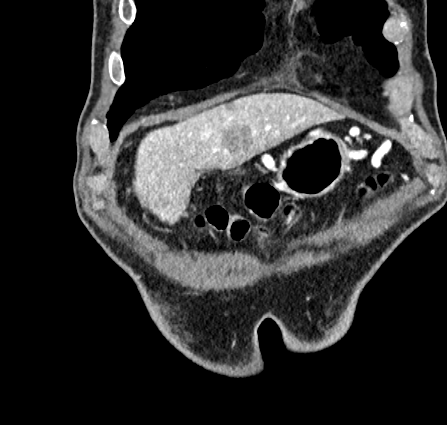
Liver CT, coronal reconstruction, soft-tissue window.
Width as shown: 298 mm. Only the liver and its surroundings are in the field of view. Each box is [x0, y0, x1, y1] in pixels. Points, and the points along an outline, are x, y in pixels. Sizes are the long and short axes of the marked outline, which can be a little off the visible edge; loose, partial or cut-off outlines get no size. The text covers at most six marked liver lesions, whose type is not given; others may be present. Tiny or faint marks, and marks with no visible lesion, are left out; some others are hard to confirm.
- Findings: This plane shows a round hypoattenuating focal lesion in the left lobe, about 22 by 22 mm.
- Appearance: It measures about 85 HU against about 145 HU in the liver around it. It is well circumscribed.
- Position: [222, 125, 251, 155].
- Impression: Round hypoattenuating focal lesion in the left lobe, up to 2.2 cm here.